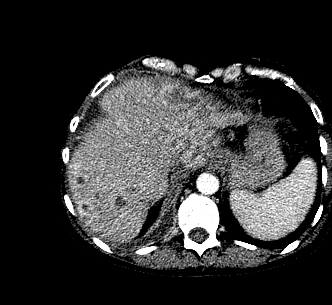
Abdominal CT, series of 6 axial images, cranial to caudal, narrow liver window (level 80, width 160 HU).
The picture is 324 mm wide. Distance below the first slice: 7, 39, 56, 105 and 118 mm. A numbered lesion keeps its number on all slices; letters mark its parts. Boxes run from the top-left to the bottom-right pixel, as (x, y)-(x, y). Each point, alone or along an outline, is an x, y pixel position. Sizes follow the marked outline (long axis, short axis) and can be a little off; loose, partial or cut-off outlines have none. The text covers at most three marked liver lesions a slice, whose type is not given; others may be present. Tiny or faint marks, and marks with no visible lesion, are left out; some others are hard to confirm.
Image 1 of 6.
This slice shows four marked liver lesions. (1) Faintly hypoattenuating mass lesion in the left lobe, at (177, 95). This slice passes near its upper end. (2) Hypoattenuating focal lesion, 11 x 11 mm, in the right lobe, posteriorly, within (115, 197)-(125, 207). (3) Hypoattenuating lesion, 8 mm, in the right lobe, within (77, 177)-(83, 183). Lesion 3 is too small to characterize. Lesion 1 measures about 65 HU against about 80 HU in the liver around it.
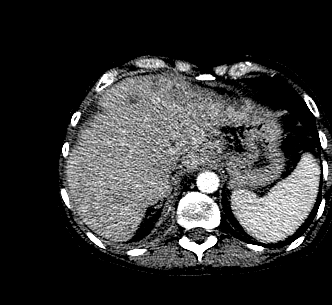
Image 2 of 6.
(4) A hypoattenuating lesion is seen in the liver; it measures about 9 mm on this slice. Location on the image: (129, 95)-(137, 103).
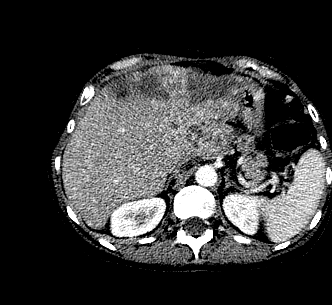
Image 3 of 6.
This slice shows three marked areas, which belong to two liver lesions. (1a) Hypoattenuating part, 59 x 27 mm, in the liver, within (109, 74)-(168, 100). (1b) 48 x 26 mm hypoattenuating part in the left hepatic lobe, within (186, 75)-(234, 102). (5) Hypoattenuating lesion, in the liver, at (198, 134). Part 1a's attenuation is about 50 HU; the adjacent liver is about 80 HU.
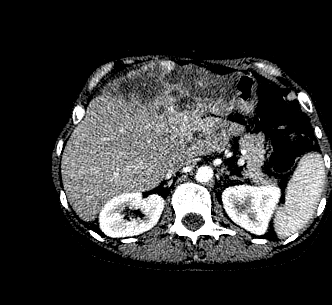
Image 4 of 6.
Two focal liver lesions are marked on this slice. (1) Hypoattenuating mass lesion mainly in the left lobe, 119 x 41 mm overall, within (108, 67)-(229, 111). (5) Hypoattenuating lesion in the liver, at (201, 137). Lesion 1's attenuation is about 50 HU; the adjacent liver is about 85 HU. It may consist of adjoining lesions.
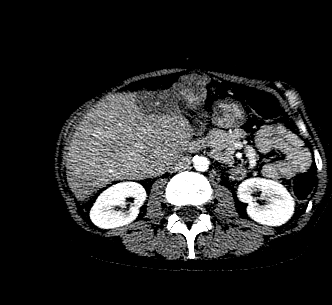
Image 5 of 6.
This slice shows two marked liver lesions. (6) Oval hypoattenuating lesion, 40 x 25 mm, in the liver, subcapsular, within (134, 90)-(173, 114). (7) Hypoattenuating lesion, in the left liver lobe, at (192, 87). Lesion 6 measures about 50 HU against about 80 HU in the liver around it.
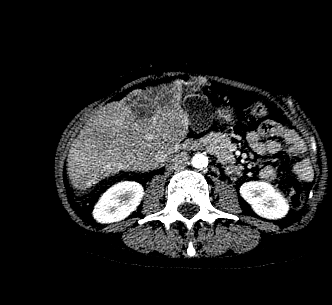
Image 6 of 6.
(6) A hypoattenuating lesion is seen in the liver; it measures about 48 x 28 mm on this slice. It measures about 55 HU against about 80 HU in the liver around it. Location on the image: (126, 86)-(174, 119).
IMPRESSION: The scan holds more than 15 marked liver lesions in both lobes.